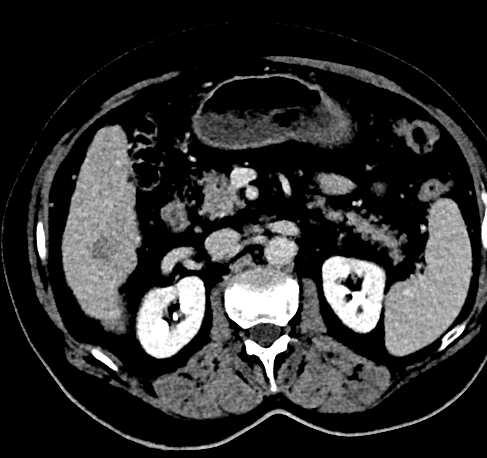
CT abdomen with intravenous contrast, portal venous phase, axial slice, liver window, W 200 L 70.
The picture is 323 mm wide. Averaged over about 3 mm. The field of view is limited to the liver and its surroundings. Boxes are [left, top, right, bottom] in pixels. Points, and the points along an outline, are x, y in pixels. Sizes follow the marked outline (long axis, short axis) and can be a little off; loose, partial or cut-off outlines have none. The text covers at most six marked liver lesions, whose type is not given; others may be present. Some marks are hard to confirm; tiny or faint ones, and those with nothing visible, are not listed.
Description: This slice shows a hypoattenuating lesion in the right hepatic lobe, about 20 by 17 mm. It measures about 70 HU against about 90 HU in the liver around it. Position: [90, 235, 118, 260].
Impression: Hypoattenuating lesion in the right hepatic lobe, 2.0 cm on this slice.